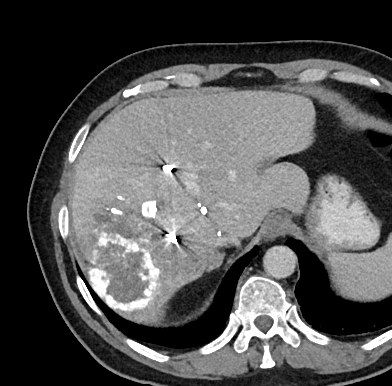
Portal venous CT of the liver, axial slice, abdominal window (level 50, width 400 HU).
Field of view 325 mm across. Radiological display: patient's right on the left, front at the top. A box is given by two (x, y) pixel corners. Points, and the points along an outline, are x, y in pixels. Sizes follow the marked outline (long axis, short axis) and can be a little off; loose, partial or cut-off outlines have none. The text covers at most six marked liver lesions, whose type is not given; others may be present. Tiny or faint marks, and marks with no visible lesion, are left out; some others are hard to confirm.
- Findings: A large heterogeneous mass is seen in the right hepatic lobe, subcapsular.
- Position: (126, 277).
- Impression: Large heterogeneous mass in the right hepatic lobe on this slice.